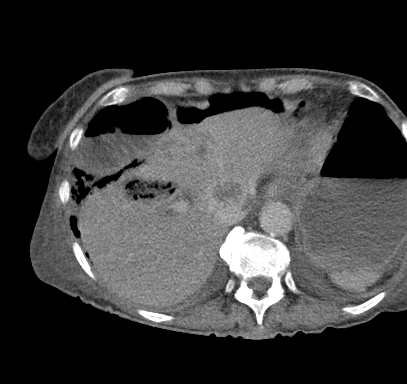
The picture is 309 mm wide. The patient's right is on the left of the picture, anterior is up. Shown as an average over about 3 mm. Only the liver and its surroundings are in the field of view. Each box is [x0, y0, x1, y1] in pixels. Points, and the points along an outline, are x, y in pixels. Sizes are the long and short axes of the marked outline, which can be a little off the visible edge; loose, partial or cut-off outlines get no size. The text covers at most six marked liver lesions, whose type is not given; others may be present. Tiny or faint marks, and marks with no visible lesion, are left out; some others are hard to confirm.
CT of the liver, axial image, soft-tissue window.
There are three marked areas on this slice; they are parts of two liver lesions. (1) Oval hypoattenuating lesion, 21 x 14 mm, in the liver, outline 228,181 233,181 239,184 241,191 240,194 235,198 220,200 214,194 215,189 218,185. (2a) Hypoattenuating part in the liver, at (166, 146). This slice passes near its upper end. (2b) Hypoattenuating part in the liver, at (201, 149). It is larger on the slices below. Lesion 1 measures about 45 HU against about 80 HU in the liver around it.